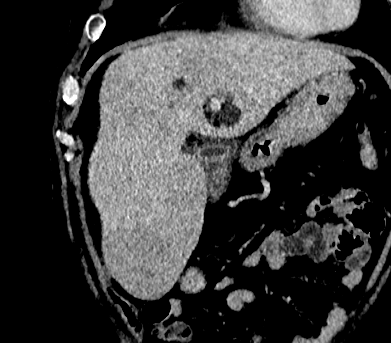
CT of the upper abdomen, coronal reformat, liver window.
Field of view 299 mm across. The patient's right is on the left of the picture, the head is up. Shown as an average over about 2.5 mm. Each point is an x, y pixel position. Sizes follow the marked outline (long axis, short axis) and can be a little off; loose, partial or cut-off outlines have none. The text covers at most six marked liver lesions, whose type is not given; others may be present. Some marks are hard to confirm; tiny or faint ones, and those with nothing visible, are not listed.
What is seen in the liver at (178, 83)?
Hypoattenuating lesion in the left hepatic lobe. This plane passes near its edge.
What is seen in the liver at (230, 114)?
Hypoattenuating focal lesion in the left lobe, about 21 by 16 mm. It is hypoattenuating to the liver parenchyma by about 60 HU (0 versus 60 HU). It is well circumscribed.